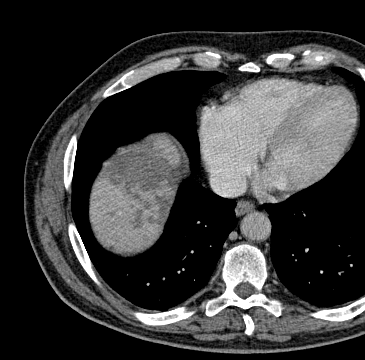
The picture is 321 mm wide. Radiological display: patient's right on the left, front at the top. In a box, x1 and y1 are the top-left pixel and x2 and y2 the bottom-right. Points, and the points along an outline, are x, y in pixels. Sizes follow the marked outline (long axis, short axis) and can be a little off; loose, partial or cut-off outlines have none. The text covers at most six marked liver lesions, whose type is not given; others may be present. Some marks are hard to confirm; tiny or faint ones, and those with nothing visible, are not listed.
CT abdomen with intravenous contrast, portal venous phase, axial image, soft-tissue window, W 360 L 60.
On this image: This slice shows at least two marked liver lesions. (1) Large hypoattenuating, poorly enhancing mass, mostly in the right hepatic lobe, at (143, 173). (2) Ovoid poorly enhancing, hypoattenuating focal lesion, 1.7 x 1.3 cm, in the right lobe, within x1=130 y1=210 x2=145 y2=228. Lesion 1 is hypoattenuating to the liver parenchyma by about 45 HU (40 versus 85 HU).
Summary: Multiple liver lesions in the right lobe.